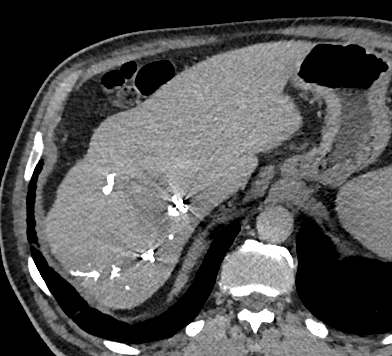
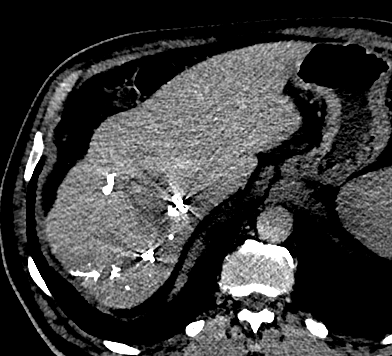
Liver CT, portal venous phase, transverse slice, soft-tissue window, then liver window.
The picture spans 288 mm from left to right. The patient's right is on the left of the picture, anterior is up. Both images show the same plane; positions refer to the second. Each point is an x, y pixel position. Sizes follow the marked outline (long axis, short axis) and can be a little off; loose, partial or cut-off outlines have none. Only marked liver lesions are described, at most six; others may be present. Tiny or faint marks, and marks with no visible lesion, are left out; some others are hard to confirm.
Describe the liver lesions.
There is a hypoattenuating, poorly enhancing mass lesion in the right lobe, measuring about 44 x 29 mm overall.
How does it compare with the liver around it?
It measures about 60 HU against about 90 HU in the liver around it. Its outline is notched, as when neighboring lesions touch.
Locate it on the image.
Position: (149, 208).